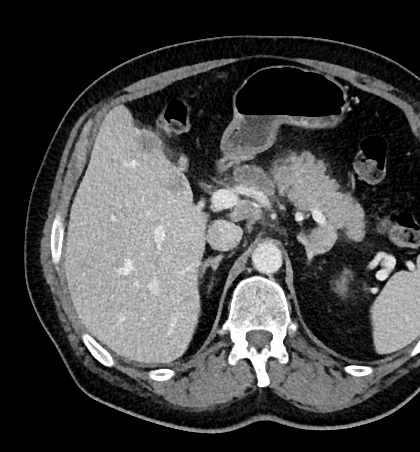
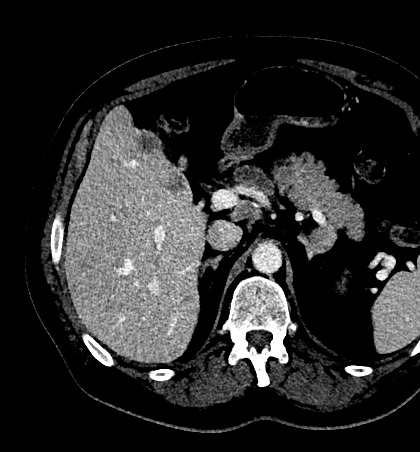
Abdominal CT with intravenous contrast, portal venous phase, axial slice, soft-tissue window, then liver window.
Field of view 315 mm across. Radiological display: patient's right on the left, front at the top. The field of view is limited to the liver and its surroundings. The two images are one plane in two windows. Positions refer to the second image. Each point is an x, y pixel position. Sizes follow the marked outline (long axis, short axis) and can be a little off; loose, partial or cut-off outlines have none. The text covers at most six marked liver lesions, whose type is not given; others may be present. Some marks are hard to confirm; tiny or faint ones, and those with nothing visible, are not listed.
FINDINGS: This slice shows at least two marked areas that join into one lesion outside it. (1a) Hypoattenuating part, in the liver, at (147, 143). It is larger on the slices above. (1b) Hypoattenuating part, in the liver, at (177, 184). This slice passes near its lower end. Part 1a's attenuation is about 60 HU; the adjacent liver is about 105 HU.